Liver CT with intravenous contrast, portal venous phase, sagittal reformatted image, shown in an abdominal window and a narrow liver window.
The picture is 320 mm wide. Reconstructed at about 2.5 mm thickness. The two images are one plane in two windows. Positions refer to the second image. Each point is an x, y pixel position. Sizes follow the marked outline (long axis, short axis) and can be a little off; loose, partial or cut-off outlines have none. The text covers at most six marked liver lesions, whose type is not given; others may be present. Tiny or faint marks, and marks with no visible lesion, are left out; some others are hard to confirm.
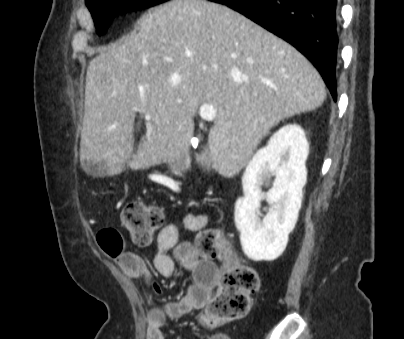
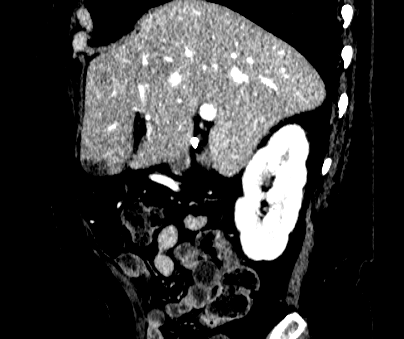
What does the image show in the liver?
This plane shows a hypoattenuating lesion in the liver.
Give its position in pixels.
It lies at (88, 163).